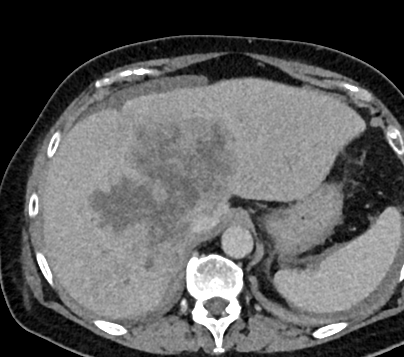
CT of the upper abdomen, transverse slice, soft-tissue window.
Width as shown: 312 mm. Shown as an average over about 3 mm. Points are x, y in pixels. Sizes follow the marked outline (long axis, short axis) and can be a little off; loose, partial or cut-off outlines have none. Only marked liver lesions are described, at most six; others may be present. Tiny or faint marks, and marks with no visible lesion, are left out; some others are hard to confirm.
Hypoattenuating mass lesion in the liver, about 12.8 x 8.3 cm overall. It is hypoattenuating to the liver parenchyma by about 45 HU (45 versus 90 HU). Its attenuation is heterogeneous, from about 20 to 75 HU. It may consist of adjoining lesions.